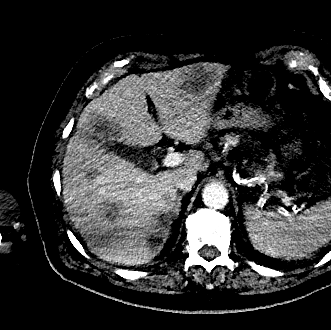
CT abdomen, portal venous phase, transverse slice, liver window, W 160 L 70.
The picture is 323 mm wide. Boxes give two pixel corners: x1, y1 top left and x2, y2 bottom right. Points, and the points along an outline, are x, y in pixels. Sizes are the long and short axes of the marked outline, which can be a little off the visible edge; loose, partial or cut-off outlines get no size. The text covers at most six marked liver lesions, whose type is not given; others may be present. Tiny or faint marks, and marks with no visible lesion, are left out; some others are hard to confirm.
On this image: There are six marked areas on this slice; they are parts of four liver lesions. (1) Hypoattenuating lesion, 38 by 28 mm, in the left liver lobe, within x1=181 y1=65 x2=217 y2=95. (2) Poorly enhancing, hypoattenuating mass lesion, 33 by 26 mm, in the right liver lobe, within x1=89 y1=115 x2=121 y2=142. (3a) Hypoattenuating, poorly enhancing part, 42 by 18 mm, mainly in the right lobe, abutting the liver capsule, within x1=146 y1=211 x2=175 y2=249. (3b) 22 by 21 mm hypoattenuating, poorly enhancing part in the right hepatic lobe, within x1=102 y1=200 x2=122 y2=220. (3c) Hypoattenuating part in the right lobe, posteriorly, at (98, 240). (4) Oval poorly enhancing, hypoattenuating focal lesion, in the right hepatic lobe, at (92, 174). It is larger on the slices below. Lesion 1 measures about 40 HU against about 65 HU in the liver around it.
Conclusion: Multiple liver lesions in both lobes, up to 4.2 cm here. All are hypoattenuating to the liver.